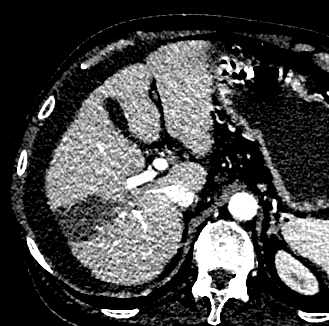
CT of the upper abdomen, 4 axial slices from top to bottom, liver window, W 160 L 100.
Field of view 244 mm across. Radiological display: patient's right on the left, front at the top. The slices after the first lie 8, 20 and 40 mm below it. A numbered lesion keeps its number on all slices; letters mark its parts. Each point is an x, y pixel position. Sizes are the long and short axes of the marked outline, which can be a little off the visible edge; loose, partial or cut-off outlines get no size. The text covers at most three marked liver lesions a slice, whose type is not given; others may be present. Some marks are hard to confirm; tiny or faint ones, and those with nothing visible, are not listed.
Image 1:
(1) Hypoattenuating mass lesion in the right hepatic lobe, about 4.6 x 3.1 cm. Its attenuation is about 60 HU; the adjacent liver is about 120 HU. It is well defined.
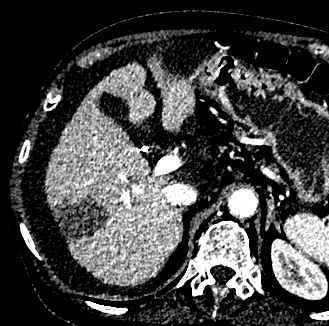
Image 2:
(1) Oval hypoattenuating lesion in the right lobe, posteriorly, about 3.9 x 3.0 cm. It is hypoattenuating to the liver parenchyma by about 55 HU (65 versus 120 HU). It is well circumscribed.
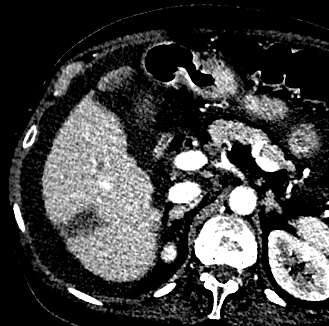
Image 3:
(1) There is an oval hypoattenuating lesion in the right hepatic lobe, toward the back, measuring about 3.3 x 1.9 cm. Its attenuation is about 65 HU; the adjacent liver is about 120 HU.
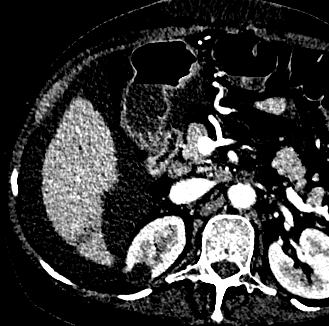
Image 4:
(1) This slice shows a hypoattenuating lesion in the right liver lobe, posteriorly. It is larger on the slices above. It is hypoattenuating to the liver parenchyma by about 35 HU (80 versus 115 HU). It lies at (82, 238).
IMPRESSION: The scan holds one marked liver lesion in the right lobe. It spans 54 mm transverse, 38 mm anteroposterior and 75 mm craniocaudal, volume about 47 mL.